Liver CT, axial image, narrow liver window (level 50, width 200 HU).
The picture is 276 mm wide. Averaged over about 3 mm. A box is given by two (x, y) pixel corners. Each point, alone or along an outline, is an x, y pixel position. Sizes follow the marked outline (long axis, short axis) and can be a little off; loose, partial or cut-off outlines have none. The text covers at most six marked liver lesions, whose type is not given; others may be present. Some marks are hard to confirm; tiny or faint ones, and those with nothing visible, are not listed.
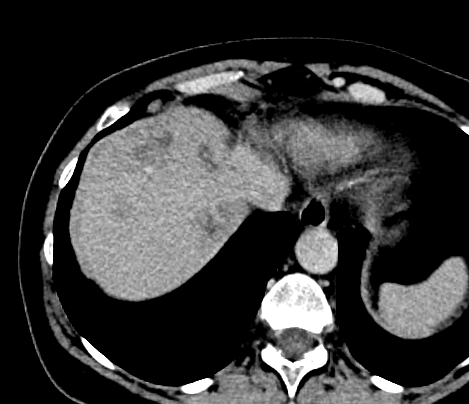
On this image: Four marked liver lesions are seen on this slice. (1) Faintly hypoattenuating mass lesion, mostly in the right hepatic lobe, at (148, 145). This slice passes near its upper end. (2) 25 x 19 mm oval hypoattenuating focal lesion in the liver, within (198, 203)-(238, 239). (3) Oval hypoattenuating lesion, 17 x 10 mm, in the liver, within (197, 145)-(218, 171). (4) Rounded slightly hypoattenuating lesion, 11 x 10 mm, in the right liver lobe, within (113, 201)-(130, 218). Lesion 1 measures about 60 HU against about 70 HU in the liver around it.
Conclusion: Four liver lesions on this slice. All are hypoattenuating to the liver.